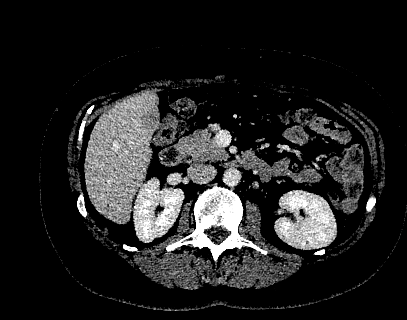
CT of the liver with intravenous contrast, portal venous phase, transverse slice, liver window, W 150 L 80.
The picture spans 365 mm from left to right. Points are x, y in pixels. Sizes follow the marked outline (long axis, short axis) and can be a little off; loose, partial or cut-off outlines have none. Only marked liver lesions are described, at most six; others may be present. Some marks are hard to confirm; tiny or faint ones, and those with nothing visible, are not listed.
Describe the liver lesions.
This slice shows a faintly hypoattenuating lesion in the liver.
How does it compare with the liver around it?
Its attenuation is about 75 HU; the adjacent liver is about 90 HU.
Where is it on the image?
Position: (153, 117).